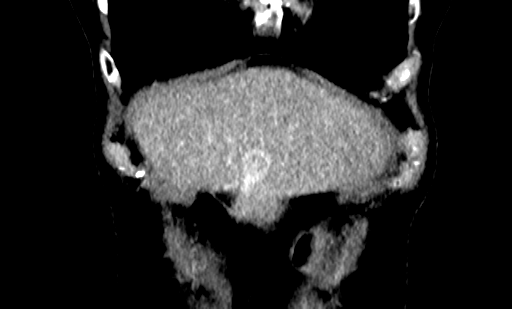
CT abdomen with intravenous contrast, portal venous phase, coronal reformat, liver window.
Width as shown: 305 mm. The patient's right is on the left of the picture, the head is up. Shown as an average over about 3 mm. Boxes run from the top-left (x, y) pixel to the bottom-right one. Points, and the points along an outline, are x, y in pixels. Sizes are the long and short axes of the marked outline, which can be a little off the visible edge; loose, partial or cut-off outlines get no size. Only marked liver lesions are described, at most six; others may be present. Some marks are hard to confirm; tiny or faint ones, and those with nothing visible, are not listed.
FINDINGS: Faintly hyperattenuating lesion in the left liver lobe, about 13 x 12 mm. Its attenuation is about 120 HU; the adjacent liver is about 110 HU. Its edge follows 252,153 262,154 266,159 266,167 260,172 249,169 247,165 247,158.
IMPRESSION: Faintly hyperattenuating lesion in the left liver lobe, up to 1.3 cm here.